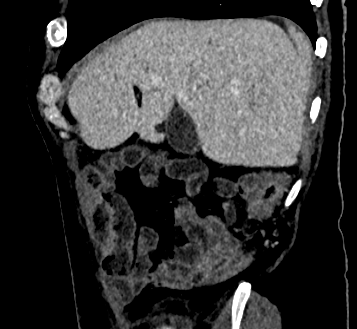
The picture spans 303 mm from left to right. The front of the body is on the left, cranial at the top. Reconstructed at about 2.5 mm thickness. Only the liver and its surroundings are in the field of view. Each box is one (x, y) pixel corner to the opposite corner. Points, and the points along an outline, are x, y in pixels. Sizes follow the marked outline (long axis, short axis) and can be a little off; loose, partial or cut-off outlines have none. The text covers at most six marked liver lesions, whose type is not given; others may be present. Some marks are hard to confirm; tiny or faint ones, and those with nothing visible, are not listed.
CT of the liver, portal venous phase, sagittal reformatted image, liver window.
Hypoattenuating lesion in the right liver lobe, about 10 by 10 mm. Its attenuation is about 15 HU; the adjacent liver is about 105 HU. It is well defined. Outline: 163,122 165,125 165,131 157,132 154,126 156,124.